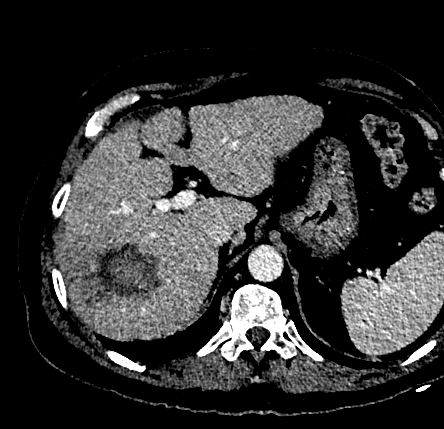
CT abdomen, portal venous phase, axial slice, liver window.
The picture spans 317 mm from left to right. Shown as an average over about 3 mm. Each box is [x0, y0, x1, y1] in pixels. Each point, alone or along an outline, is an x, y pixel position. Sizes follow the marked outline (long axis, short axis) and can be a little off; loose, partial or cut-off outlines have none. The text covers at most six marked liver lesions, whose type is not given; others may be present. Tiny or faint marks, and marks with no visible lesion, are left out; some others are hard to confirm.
- Findings: This slice shows a hypoattenuating, poorly enhancing lesion in the right liver lobe, toward the back, about 58 x 42 mm.
- Appearance: It is hypoattenuating to the liver parenchyma by about 35 HU (45 versus 80 HU).
- Position: Its bounding box is [84, 244, 160, 301].
- Impression: Hypoattenuating, poorly enhancing lesion in the right liver lobe, 5.8 cm on this slice.